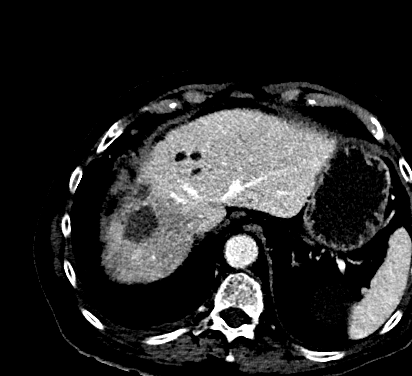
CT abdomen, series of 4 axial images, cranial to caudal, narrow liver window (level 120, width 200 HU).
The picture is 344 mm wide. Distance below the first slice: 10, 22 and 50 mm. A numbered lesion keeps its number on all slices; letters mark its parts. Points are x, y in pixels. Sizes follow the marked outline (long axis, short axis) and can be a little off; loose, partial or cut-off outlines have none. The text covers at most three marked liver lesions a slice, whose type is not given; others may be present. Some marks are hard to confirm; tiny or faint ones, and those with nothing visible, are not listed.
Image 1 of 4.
This slice shows five marked liver lesions. (1) Hypoattenuating mass, 3.4 x 2.9 cm, in the liver, at (141, 224). (2) 0.9 x 0.7 cm hypoattenuating focal lesion in the liver, at (180, 156). (3) Hypoattenuating lesion, 0.9 x 0.7 cm, in the liver, at (195, 155). At this size, lesions 2 and 3 are too small to characterize. Lesion 1's attenuation is about 60 HU; the adjacent liver is about 130 HU. It is well defined.
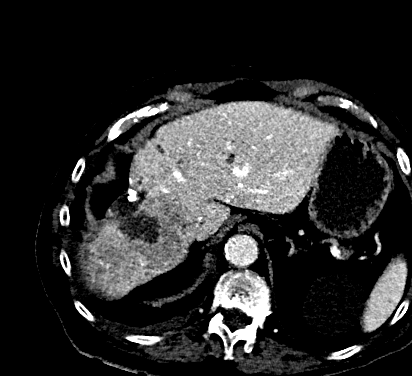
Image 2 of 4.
Two focal liver lesions are marked on this slice. (1) 3.7 x 2.6 cm ovoid hypoattenuating lesion in the liver, at (138, 226). (4) Hypoattenuating lesion, 0.5 cm, in the liver, at (158, 147). At this size, lesion 4 is too small to characterize. Lesion 1 measures about 50 HU against about 125 HU in the liver around it.
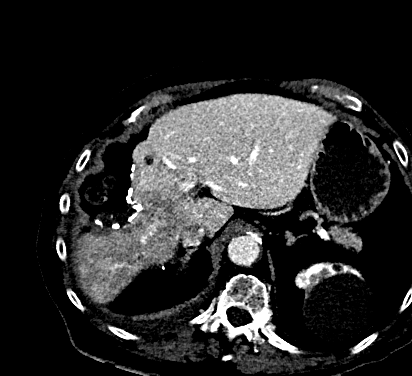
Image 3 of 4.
(5) A hypoattenuating focal lesion is seen in the liver; it measures about 0.8 cm on this slice. At this size it is too small to characterize. Position: (148, 159).
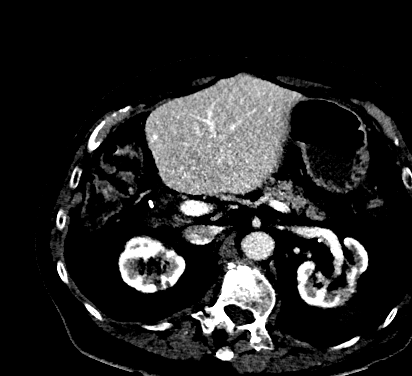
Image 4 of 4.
No liver lesion is outlined on this slice.
Impression: Seven marked liver lesions are seen on these slices. The largest spans 34 mm transverse, 32 mm anteroposterior and 30 mm craniocaudal, volume about 16 mL.